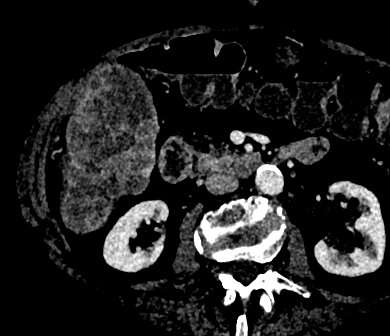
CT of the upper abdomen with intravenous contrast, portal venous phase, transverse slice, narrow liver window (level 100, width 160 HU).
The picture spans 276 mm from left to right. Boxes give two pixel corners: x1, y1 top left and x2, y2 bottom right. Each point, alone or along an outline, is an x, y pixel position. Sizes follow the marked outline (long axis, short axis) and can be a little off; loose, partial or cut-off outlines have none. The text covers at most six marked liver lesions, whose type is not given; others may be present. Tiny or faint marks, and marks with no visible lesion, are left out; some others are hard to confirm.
Lesion mostly in the right hepatic lobe, about 120 x 63 mm. It is partially enhancing, ranging from about 35 to 85 HU. Location on the image: x1=61 y1=67 x2=156 y2=232.